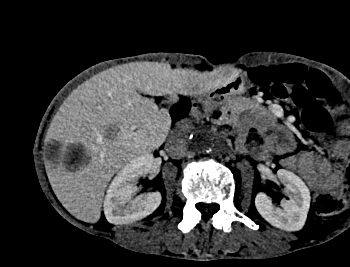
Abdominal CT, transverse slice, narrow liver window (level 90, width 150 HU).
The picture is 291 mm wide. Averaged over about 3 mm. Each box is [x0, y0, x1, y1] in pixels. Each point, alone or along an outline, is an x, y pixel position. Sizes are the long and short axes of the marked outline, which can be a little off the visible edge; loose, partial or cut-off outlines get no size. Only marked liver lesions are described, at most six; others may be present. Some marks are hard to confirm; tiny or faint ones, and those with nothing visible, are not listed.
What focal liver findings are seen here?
This slice shows two marked liver lesions. (1) Ovoid hypoattenuating mass lesion, 4.2 x 2.5 cm, in the right liver lobe, outline 51,140 55,140 63,144 69,143 82,144 86,148 90,156 90,160 88,164 74,172 67,171 59,166 56,167 50,166 43,160 41,153 44,145. (2) Oval hypoattenuating lesion in the right liver lobe, at (111, 131). It is larger on the slices above.
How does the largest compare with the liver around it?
Lesion 1's attenuation is about 60 HU; the adjacent liver is about 95 HU.